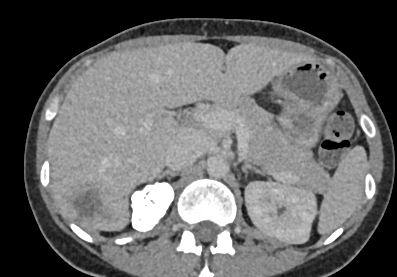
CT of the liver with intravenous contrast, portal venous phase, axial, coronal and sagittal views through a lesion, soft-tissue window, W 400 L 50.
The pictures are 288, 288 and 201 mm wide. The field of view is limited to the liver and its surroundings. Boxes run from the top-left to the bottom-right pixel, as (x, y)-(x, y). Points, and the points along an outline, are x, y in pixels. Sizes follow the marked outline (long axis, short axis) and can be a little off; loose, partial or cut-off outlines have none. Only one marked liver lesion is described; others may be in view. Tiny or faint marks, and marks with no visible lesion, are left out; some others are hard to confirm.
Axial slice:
This slice shows a hypoattenuating lesion in the right hepatic lobe, posteriorly. It measures about 55 HU against about 95 HU in the liver around it. It is partially enhancing, ranging from about 20 to 90 HU. It lies at (90, 201).
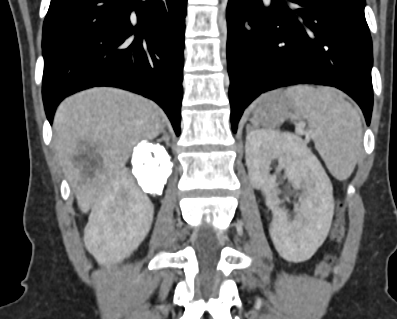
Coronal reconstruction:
Location on the image: (89, 157).
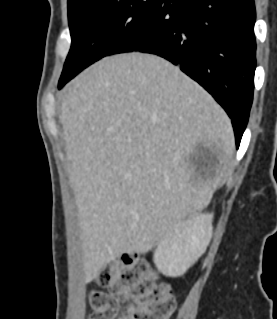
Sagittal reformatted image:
39 x 31 mm. It lies within (182, 136)-(224, 186).
IMPRESSION: Hypoattenuating lesion in the right hepatic lobe.